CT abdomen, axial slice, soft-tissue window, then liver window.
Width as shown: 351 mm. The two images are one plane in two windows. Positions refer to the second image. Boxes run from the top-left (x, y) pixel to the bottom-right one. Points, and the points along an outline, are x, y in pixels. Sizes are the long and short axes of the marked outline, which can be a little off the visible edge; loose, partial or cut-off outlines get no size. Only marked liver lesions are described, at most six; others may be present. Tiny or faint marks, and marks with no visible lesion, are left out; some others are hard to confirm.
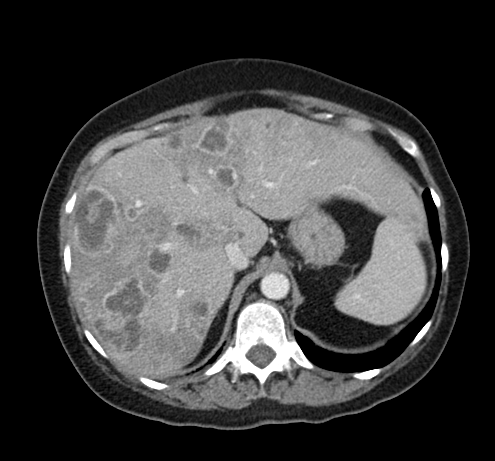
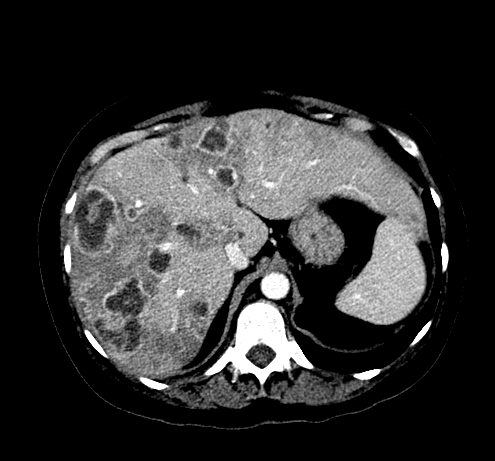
On this image: This slice shows at least ten marked areas, which belong to at least six liver lesions. (1a) Large hypoattenuating part, mostly in the right hepatic lobe, at (154, 225). (1b) 44 x 33 mm oval hypoattenuating part in the right lobe, within (71, 190) to (117, 251). (2) Lobulated hypoattenuating lesion, mostly in the right hepatic lobe, at (196, 322). (3a) Hypoattenuating part in the left lobe, at (215, 139). It is larger on the slices below. (4) 13 x 11 mm hypoattenuating lesion in the left hepatic lobe, within (217, 169) to (232, 185). (3b) Faintly hypoattenuating part in the liver, at (186, 160). This slice passes near its upper end. Part 1a is hypoattenuating to the liver parenchyma by about 35 HU (60 versus 95 HU). It is heterogeneous, ranging from about 15 to 95 HU. It could be a cluster of lesions or two adjacent lesions that have merged.
Conclusion: Multiple liver lesions in both lobes. All are hypoattenuating to the liver.